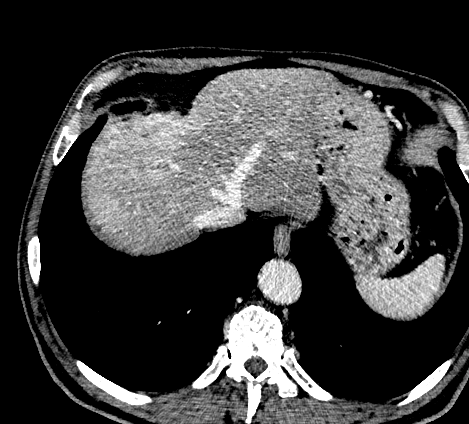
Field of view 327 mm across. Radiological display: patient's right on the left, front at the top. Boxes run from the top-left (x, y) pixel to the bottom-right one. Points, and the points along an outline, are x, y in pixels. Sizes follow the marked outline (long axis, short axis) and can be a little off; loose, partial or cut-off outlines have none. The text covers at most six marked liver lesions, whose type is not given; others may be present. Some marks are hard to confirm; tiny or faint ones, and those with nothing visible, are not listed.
Portal venous abdominal CT, axial slice, narrow liver window (level 70, width 200 HU).
A heterogeneously enhancing lesion is seen in the liver. This slice passes near its upper end. Location on the image: (196, 154).